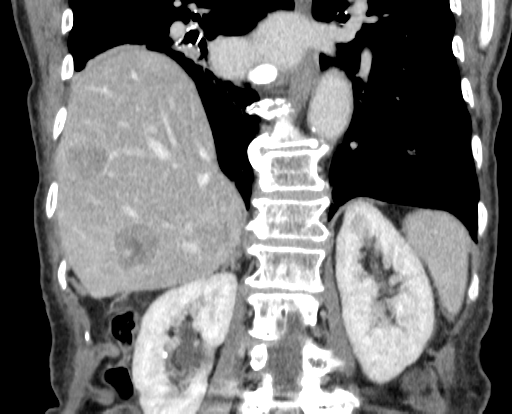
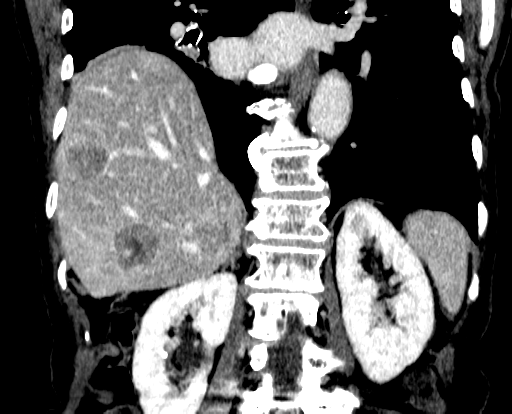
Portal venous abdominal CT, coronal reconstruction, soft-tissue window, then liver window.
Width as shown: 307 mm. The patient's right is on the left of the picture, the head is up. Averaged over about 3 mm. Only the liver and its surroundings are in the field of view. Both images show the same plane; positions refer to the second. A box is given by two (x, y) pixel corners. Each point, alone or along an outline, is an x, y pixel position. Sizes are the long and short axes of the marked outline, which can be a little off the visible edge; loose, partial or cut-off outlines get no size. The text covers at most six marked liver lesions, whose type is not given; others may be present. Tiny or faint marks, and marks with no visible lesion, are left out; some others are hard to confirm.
This plane shows three marked liver lesions. (1) 30 by 26 mm hypoattenuating lesion in the right lobe, within (115, 223)-(158, 268). (2) Hypoattenuating lesion, 23 by 19 mm, in the right lobe, within (69, 145)-(107, 176). (3) Faintly hypoattenuating lesion in the right liver lobe, at (220, 234). Only its margin lies in this plane. Lesion 1 is hypoattenuating to the liver parenchyma by about 35 HU (80 versus 115 HU). It enhances unevenly, from about 50 to 105 HU.